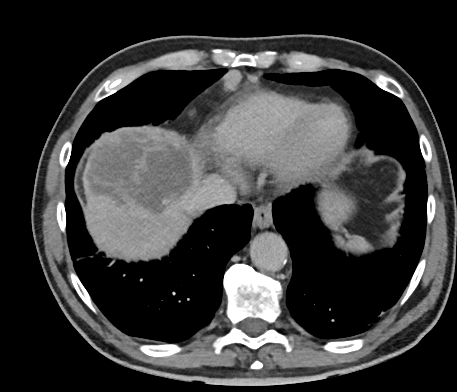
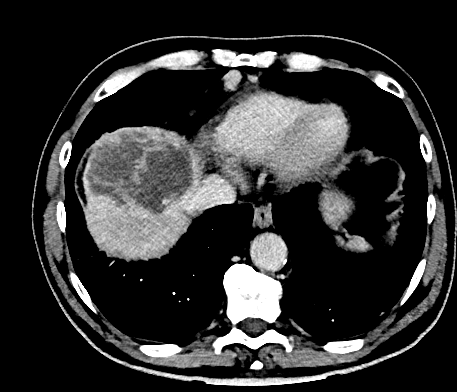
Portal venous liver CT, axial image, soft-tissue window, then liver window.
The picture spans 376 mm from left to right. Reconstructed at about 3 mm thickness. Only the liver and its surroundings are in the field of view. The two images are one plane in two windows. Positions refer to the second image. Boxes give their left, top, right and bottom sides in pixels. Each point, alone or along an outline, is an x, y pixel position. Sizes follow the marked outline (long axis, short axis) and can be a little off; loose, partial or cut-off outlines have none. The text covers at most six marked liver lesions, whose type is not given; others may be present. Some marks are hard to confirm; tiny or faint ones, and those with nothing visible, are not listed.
{"findings": "This slice shows a hypoattenuating, poorly enhancing mass mainly in the right lobe, about 8.8 x 7.1 cm.", "appearance": "It is hypoattenuating to the liver parenchyma by about 50 HU (40 versus 90 HU).", "position": "It lies within left=88, top=132, right=192, bottom=212.", "impression": "Hypoattenuating, poorly enhancing mass mainly in the right lobe, 8.8 cm on this slice."}